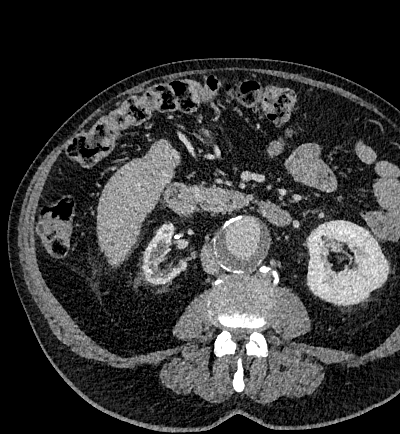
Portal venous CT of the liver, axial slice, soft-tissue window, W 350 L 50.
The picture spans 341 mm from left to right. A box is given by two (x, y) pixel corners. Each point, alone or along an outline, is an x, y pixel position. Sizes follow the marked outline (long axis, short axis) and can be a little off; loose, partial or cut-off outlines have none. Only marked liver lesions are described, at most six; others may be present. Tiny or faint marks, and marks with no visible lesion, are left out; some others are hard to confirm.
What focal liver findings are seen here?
This slice shows a hypoattenuating lesion in the liver. This slice passes near its lower end.
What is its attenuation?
It measures about 65 HU against about 85 HU in the liver around it.
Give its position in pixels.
Position: (164, 168).